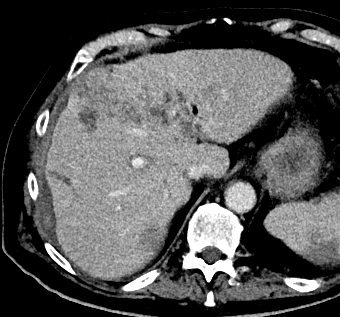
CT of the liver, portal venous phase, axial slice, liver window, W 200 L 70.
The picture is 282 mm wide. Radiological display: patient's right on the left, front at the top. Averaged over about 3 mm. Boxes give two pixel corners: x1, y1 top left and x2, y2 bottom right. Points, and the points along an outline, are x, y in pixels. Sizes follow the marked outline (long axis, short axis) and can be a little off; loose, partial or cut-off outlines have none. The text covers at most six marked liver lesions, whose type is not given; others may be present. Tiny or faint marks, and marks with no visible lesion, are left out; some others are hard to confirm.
At least two marked liver lesions are seen on this slice. (1) Large hypoattenuating mass mainly in the right lobe, at (92, 92). This slice passes near its upper end. (2) Oval hypoattenuating lesion, 21 by 16 mm, in the right lobe, posteriorly, outline 150,224 153,224 158,228 161,242 157,248 154,248 142,241 142,234 146,227. Lesion 1's attenuation is about 65 HU; the adjacent liver is about 90 HU. Its outline is notched, as when neighboring lesions touch.